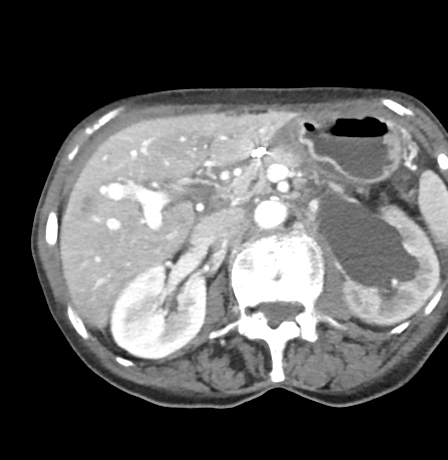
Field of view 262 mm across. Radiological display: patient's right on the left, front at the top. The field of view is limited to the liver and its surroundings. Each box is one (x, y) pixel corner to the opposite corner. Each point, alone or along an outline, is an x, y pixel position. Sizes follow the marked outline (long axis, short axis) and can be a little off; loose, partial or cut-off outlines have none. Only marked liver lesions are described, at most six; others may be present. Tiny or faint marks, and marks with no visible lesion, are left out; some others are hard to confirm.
Liver CT, transverse slice, soft-tissue window.
Description: Hypoattenuating lesion in the right lobe. This slice passes near its lower end. It is hypoattenuating to the liver parenchyma by about 45 HU (95 versus 140 HU). It lies at (87, 203).
IMPRESSION: Hypoattenuating lesion in the right lobe on this slice.